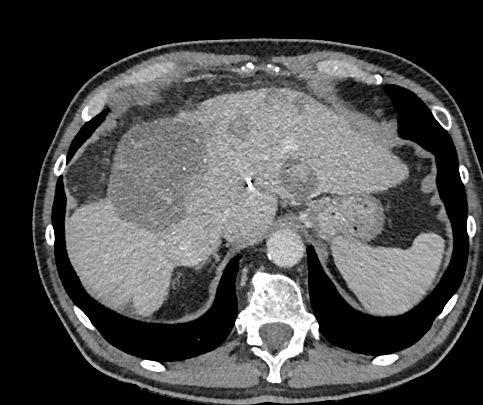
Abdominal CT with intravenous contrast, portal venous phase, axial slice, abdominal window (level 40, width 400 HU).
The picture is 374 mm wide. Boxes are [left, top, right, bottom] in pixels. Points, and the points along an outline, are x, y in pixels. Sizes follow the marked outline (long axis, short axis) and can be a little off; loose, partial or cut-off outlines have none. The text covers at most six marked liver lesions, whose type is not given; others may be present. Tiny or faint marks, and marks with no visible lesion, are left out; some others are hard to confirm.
On this image: This slice shows at least five marked liver lesions. (1) Oval poorly enhancing, hypoattenuating lesion, 94 by 66 mm, mainly in the right lobe, subcapsular, outline 176,121 186,121 199,127 199,160 202,168 202,175 185,198 184,206 186,213 184,218 172,224 164,231 155,233 146,228 138,227 118,216 109,197 110,181 114,170 120,163 124,140 135,127 145,124 162,124. (2) 35 by 28 mm hypoattenuating mass in the left lobe, outline 290,155 299,157 306,162 316,174 317,186 312,193 305,197 294,196 289,193 280,182 279,174 281,167 283,162. (3) 19 by 15 mm poorly enhancing, hypoattenuating lesion in the left liver lobe, outline 240,115 248,119 248,131 242,137 235,137 229,133 228,125. (4) Ovoid hypoattenuating lesion, 20 by 13 mm, in the left liver lobe, subcapsular, outline 269,88 277,88 285,92 287,99 286,101 277,102 270,106 266,106 262,102 262,99 264,97 265,91. (5) 13 by 11 mm poorly enhancing, hypoattenuating lesion in the left hepatic lobe, outline 297,97 303,97 306,101 305,109 301,113 298,112 293,105 293,101. Lesion 1 measures about 40 HU against about 90 HU in the liver around it.
Impression: Multiple liver lesions in both lobes, up to 9.4 cm here. All are hypoattenuating to the liver.